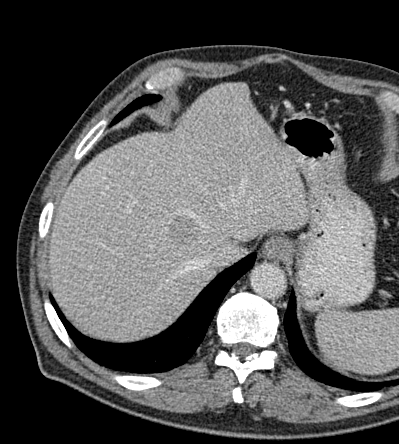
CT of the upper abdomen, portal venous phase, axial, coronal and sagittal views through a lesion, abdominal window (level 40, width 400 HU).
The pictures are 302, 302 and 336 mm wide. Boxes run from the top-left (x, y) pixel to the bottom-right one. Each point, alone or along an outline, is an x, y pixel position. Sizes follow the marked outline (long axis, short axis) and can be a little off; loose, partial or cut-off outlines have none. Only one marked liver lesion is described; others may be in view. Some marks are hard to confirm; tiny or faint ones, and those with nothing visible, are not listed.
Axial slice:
A round hypoattenuating lesion is seen in the liver; it measures about 2.3 x 2.2 cm on this slice. Its attenuation is about 75 HU; the adjacent liver is about 100 HU. Its outline runs through 177,216 191,218 198,226 198,233 196,237 187,244 177,243 172,239 169,234 169,227 174,218.
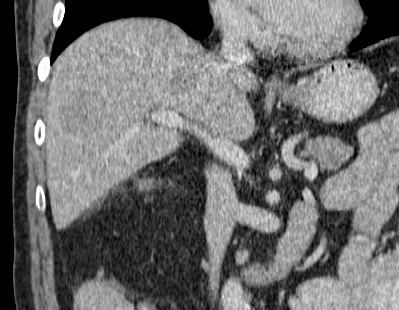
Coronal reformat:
2.3 x 2.1 cm. Outline: 177,67 190,67 195,71 196,82 194,88 190,92 186,92 185,94 173,92 170,84 170,79 174,69 176,69.
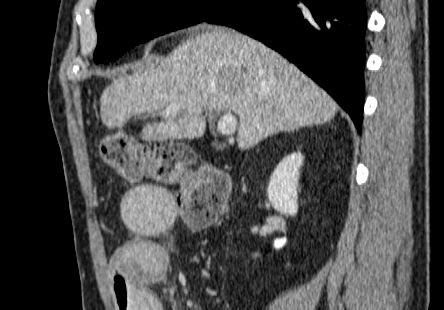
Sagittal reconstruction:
2.5 x 2.4 cm. Its outline runs through 224,65 235,65 240,69 242,69 243,67 245,69 243,75 244,86 242,90 237,94 226,94 225,92 222,92 217,86 217,73 219,69.
IMPRESSION: The lesion has a longest axial diameter of 23 mm over all slices, spans 22 mm from top to bottom and holds about 6.2 mL.